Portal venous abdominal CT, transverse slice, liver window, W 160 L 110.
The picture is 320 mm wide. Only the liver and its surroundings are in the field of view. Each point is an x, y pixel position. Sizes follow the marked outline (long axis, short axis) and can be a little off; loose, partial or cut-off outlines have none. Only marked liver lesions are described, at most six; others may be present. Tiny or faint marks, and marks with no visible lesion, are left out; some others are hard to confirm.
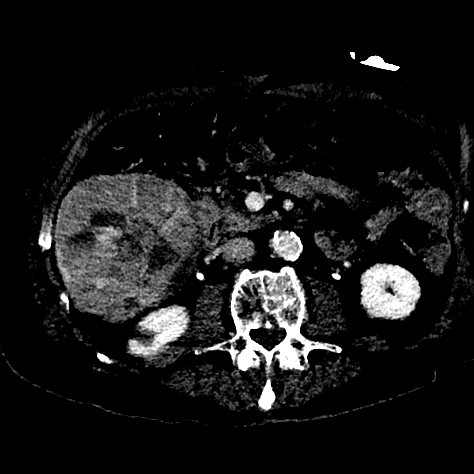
FINDINGS: This slice shows a rounded lesion mainly in the right lobe, about 107 x 91 mm. It enhances unevenly, from about 40 to 115 HU.
Impression: Rounded lesion mainly in the right lobe, 10.7 cm on this slice.